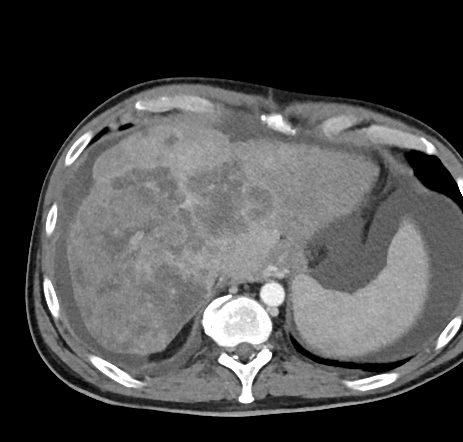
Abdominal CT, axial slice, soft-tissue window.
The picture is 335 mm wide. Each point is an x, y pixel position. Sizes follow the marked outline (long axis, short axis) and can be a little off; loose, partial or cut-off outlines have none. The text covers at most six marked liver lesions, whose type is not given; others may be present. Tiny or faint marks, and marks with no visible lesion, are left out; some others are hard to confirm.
- Findings: This slice shows at least three marked liver lesions. (1) Large hypoattenuating lesion in the liver, at (228, 203). (2) 10 by 8 mm hypoattenuating lesion in the liver, at (171, 140). (3) Hypoattenuating focal lesion, 5 mm, in the liver, at (144, 131). Lesion 3 is too small to characterize.
- Appearance: Lesion 1 is hypoattenuating to the liver parenchyma by about 25 HU (50 versus 75 HU). It may consist of adjoining lesions.
- Impression: Multiple liver lesions in both lobes. All are hypoattenuating to the liver.